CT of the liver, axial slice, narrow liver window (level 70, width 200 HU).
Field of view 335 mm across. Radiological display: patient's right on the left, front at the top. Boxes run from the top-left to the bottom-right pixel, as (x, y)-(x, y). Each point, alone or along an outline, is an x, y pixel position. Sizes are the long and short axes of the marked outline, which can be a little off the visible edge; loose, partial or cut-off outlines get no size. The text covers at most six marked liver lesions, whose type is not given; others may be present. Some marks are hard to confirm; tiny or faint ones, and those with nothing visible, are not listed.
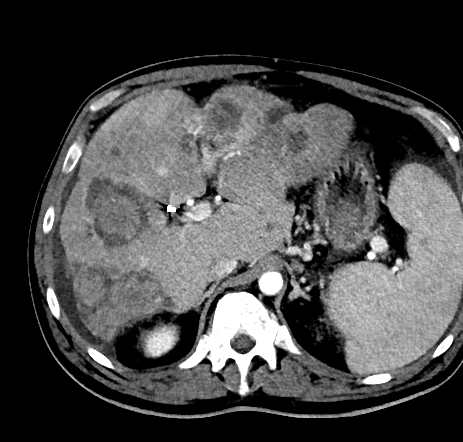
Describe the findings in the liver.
There are at least seven marked areas on this slice; they are parts of at least four liver lesions. (1a) Hypoattenuating part, 79 x 48 mm, in the right hepatic lobe, outline (75, 262) (113, 266) (122, 273) (145, 270) (156, 279) (165, 293) (171, 299) (173, 306) (169, 309) (156, 310) (141, 315) (124, 316) (119, 318) (105, 330) (95, 330) (90, 327) (81, 316) (79, 303) (74, 288) (74, 281) (71, 273) (71, 267). (1b) Hypoattenuating part, 55 x 44 mm, mainly in the right lobe, outline (96, 177) (104, 177) (116, 183) (125, 183) (133, 186) (147, 200) (148, 227) (139, 238) (134, 239) (124, 245) (111, 248) (108, 247) (103, 240) (91, 229) (90, 217) (86, 207) (86, 197) (88, 185) (92, 179). (1c) Hypoattenuating part in the left lobe, at (282, 136). (2) Rounded hypoattenuating lesion, 28 x 26 mm, in the left liver lobe, outline (219, 98) (228, 99) (241, 109) (239, 123) (236, 129) (231, 132) (216, 133) (211, 131) (206, 124) (206, 112) (214, 101). (1d) 9 mm hypoattenuating part in the right hepatic lobe, outline (114, 147) (118, 148) (121, 153) (117, 158) (113, 158) (109, 154) (110, 150). (3) Hypoattenuating lesion in the liver, at (186, 146).
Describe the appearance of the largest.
Part 1a's attenuation is about 60 HU; the adjacent liver is about 85 HU.